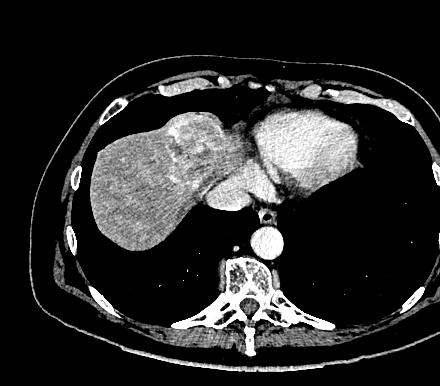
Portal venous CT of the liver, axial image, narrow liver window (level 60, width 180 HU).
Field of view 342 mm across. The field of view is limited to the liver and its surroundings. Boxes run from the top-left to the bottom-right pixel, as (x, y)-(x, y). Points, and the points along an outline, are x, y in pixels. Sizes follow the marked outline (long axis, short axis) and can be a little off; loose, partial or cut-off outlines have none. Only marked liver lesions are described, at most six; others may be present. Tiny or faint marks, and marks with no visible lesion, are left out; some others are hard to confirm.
Description: A lesion with heterogeneous enhancement is seen in the liver. It is larger on the slices below. Its values run from about 50 to 125 HU. Position: (198, 146).
Impression: Lesion with heterogeneous enhancement in the liver.